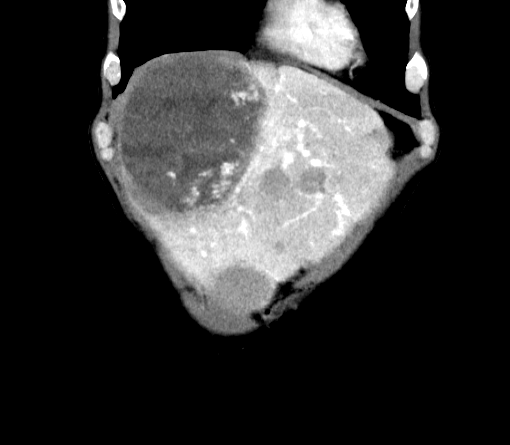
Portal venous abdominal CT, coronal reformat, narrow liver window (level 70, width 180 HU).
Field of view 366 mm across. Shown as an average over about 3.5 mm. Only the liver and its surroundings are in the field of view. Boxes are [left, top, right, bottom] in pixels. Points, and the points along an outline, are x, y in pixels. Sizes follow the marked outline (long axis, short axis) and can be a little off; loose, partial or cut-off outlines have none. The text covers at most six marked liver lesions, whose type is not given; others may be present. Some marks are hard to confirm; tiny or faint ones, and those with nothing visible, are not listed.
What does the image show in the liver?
Five focal liver lesions are marked on this plane. (1) Large hypoattenuating mass in the liver, at (196, 119). (2) Lobulated hypoattenuating mass lesion, 47 by 24 mm overall, in the left lobe, within [260, 166, 325, 198]. (3) Faintly hypoattenuating mass lesion, mostly in the left hepatic lobe, at (231, 281). This plane passes near its edge. (4) Hypoattenuating focal lesion in the left lobe, at (378, 134). Only its margin lies in this plane. (5) Hypoattenuating lesion, in the left hepatic lobe, at (278, 245). This plane passes near its edge.
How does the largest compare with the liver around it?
Lesion 1 is hypoattenuating to the liver parenchyma by about 60 HU (50 versus 110 HU). It enhances only in part, measuring from about 35 to 90 HU.